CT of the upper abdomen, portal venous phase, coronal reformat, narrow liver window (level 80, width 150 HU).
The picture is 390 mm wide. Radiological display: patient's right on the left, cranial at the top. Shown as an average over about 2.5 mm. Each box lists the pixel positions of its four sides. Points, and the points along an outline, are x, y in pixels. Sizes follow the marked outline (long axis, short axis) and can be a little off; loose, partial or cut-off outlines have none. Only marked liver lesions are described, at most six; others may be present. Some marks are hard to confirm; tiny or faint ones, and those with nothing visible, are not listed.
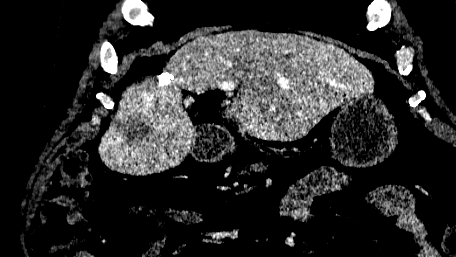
Description: There is a rounded hypoattenuating, poorly enhancing lesion mainly in the right lobe, measuring about 34 by 29 mm. Its attenuation is about 60 HU; the adjacent liver is about 100 HU. Location on the image: left=115, top=112, right=153, bottom=145.
Summary: Rounded hypoattenuating, poorly enhancing lesion, 3.4 cm, mainly in the right lobe.